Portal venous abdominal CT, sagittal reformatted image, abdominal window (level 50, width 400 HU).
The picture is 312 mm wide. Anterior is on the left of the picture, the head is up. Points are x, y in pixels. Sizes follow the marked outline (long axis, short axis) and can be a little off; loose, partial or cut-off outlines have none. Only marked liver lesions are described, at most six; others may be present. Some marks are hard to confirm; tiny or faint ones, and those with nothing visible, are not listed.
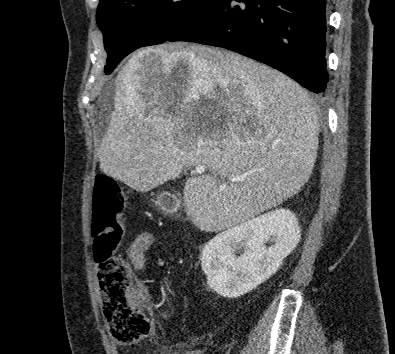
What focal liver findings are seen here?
Large lobulated heterogeneously enhancing mass in the liver.
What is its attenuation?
It enhances only in part, measuring from about 20 to 135 HU. Its outline is notched, as when neighboring lesions touch.
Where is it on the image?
Location on the image: (176, 89).